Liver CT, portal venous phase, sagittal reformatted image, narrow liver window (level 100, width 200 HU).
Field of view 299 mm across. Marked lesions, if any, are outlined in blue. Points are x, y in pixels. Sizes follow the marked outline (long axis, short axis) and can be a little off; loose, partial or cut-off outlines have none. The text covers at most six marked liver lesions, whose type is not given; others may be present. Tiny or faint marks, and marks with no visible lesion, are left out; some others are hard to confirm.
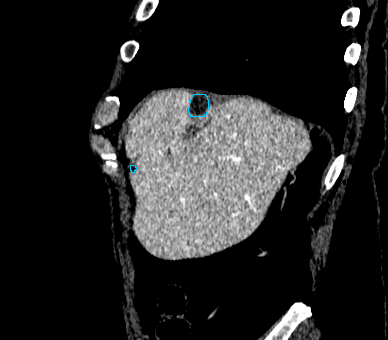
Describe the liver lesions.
This plane shows two marked liver lesions. (1) Hypoattenuating lesion, 19 x 15 mm, in the right hepatic lobe, at (199, 104). (2) Hypoattenuating lesion, 5 mm, in the right liver lobe, anteriorly, at (133, 168). Lesion 2 is too small to characterize.
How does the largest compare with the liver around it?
Lesion 1's attenuation is about 20 HU; the adjacent liver is about 120 HU.